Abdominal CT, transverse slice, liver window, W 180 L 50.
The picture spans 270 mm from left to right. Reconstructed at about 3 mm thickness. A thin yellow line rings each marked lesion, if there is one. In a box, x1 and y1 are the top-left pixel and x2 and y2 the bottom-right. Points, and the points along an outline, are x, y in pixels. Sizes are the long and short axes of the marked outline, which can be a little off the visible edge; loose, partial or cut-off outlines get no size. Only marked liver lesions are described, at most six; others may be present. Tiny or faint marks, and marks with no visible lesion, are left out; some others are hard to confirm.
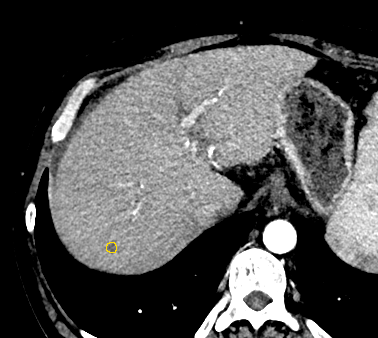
- Findings: This slice shows a hypoattenuating lesion in the right lobe, posteriorly, about 0.7 cm.
- Impression: Hypoattenuating lesion in the right lobe, 7 mm on this slice.